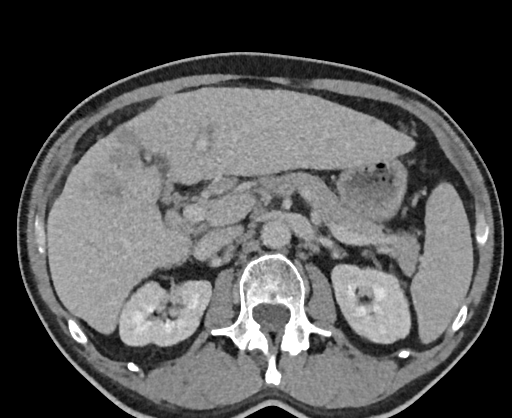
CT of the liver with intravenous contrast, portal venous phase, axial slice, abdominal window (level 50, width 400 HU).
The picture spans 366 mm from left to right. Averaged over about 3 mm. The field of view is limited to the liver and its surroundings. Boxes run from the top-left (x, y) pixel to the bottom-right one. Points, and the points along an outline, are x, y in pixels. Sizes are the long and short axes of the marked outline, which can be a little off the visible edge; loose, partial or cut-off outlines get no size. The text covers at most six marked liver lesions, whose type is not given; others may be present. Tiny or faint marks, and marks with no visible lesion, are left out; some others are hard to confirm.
FINDINGS: A hypoattenuating lesion is seen in the right liver lobe. It is larger on the slices above. Its attenuation is about 70 HU; the adjacent liver is about 95 HU. Its outline is notched, as when neighboring lesions touch. Position: (124, 159).
Summary: Hypoattenuating lesion in the right liver lobe.